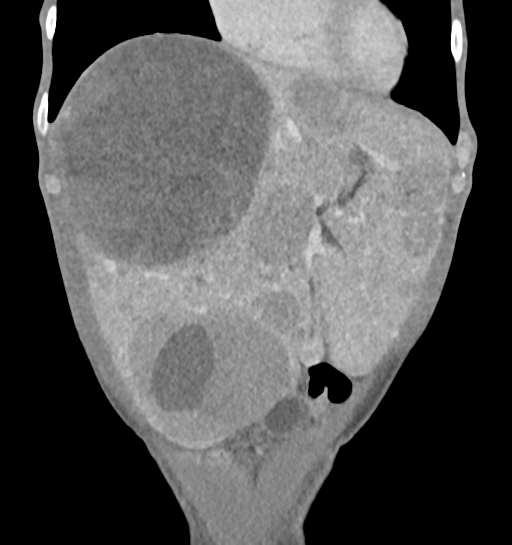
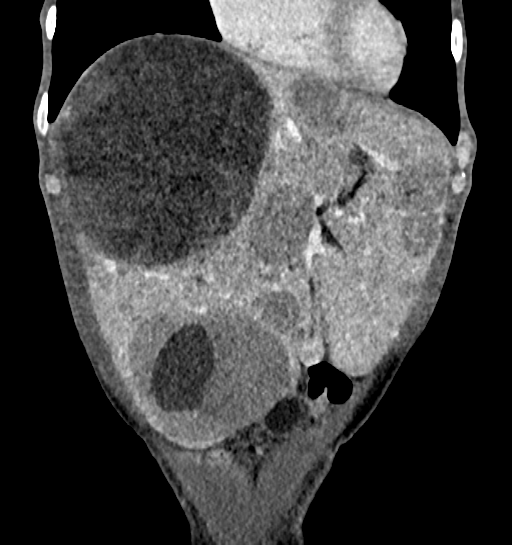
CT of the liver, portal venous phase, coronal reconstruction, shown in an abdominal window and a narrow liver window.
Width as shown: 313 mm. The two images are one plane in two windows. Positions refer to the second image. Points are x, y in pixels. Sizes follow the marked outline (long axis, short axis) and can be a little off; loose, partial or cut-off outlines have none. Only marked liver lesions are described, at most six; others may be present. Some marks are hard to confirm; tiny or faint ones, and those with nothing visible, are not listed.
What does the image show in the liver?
There are seven marked areas on this plane; they are parts of five liver lesions. (1a) Large hypoattenuating, poorly enhancing part in the liver, subcapsular, at (162, 144). (2) Large lobulated hypoattenuating lesion in the liver, at (209, 377). (1b) 52 x 41 mm hypoattenuating part in the left liver lobe, at (279, 225). (3) Hypoattenuating mass lesion, in the left lobe, at (416, 188). (4) 43 x 37 mm round hypoattenuating lesion in the left lobe, at (318, 110). (1c) Hypoattenuating part, 5 mm, in the right hepatic lobe, at (119, 271).
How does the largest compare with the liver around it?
Part 1a measures about 35 HU against about 110 HU in the liver around it.